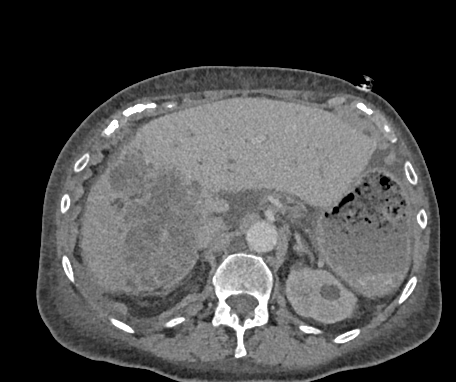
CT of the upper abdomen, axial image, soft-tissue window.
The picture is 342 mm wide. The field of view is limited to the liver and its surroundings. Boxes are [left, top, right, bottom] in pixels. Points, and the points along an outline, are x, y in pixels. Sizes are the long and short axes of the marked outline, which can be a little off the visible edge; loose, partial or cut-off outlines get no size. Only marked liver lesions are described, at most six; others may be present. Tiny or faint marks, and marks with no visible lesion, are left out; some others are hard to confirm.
- Findings: Hypoattenuating mass mainly in the right lobe, about 104 by 60 mm.
- Appearance: Its attenuation is about 40 HU; the adjacent liver is about 70 HU.
- Position: 132,151 140,152 146,161 156,166 173,167 186,182 196,181 200,185 201,218 194,230 195,255 186,272 170,283 146,287 135,285 127,278 128,267 123,258 121,230 124,207 131,197 112,188 109,172.
- Impression: Hypoattenuating mass, 10.4 cm, mainly in the right lobe.